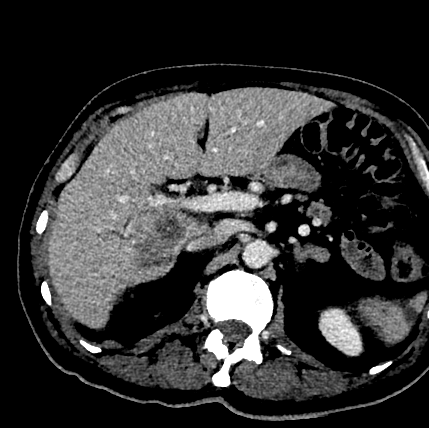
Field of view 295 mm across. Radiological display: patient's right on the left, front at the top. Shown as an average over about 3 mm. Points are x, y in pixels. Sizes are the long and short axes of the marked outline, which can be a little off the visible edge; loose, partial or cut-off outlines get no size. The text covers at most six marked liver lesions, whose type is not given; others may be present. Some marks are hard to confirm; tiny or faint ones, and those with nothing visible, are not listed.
CT of the upper abdomen with intravenous contrast, portal venous phase, axial slice, liver window, W 200 L 80.
On this image: An ovoid hypoattenuating mass lesion is seen mainly in the right lobe; it measures about 4.9 x 3.8 cm on this slice. It measures about 65 HU against about 90 HU in the liver around it. It is partially enhancing, ranging from about 35 to 95 HU.
Summary: Ovoid hypoattenuating mass lesion mainly in the right lobe, up to 4.9 cm here.